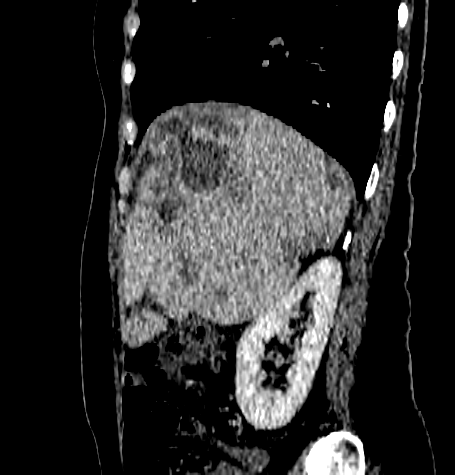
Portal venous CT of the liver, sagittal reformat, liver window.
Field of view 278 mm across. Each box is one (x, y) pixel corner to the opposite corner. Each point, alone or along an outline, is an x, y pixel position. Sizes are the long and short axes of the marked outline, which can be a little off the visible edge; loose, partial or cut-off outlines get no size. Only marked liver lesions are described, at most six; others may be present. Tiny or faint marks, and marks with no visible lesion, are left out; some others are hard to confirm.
Findings: There are four marked areas on this plane; they are parts of two liver lesions. (1a) Large hypoattenuating part, in the liver, subcapsular, at (191, 150). (1b) Hypoattenuating part in the right liver lobe, subcapsular, at (295, 247). (1c) Part mostly in the right hepatic lobe, at (179, 279). (2) Hypoattenuating lesion, in the right lobe, at (331, 179). Part 1a's attenuation is about 55 HU; the adjacent liver is about 90 HU. It is partially enhancing, ranging from about 20 to 90 HU. It may consist of adjoining lesions.
IMPRESSION: Multiple liver lesions.